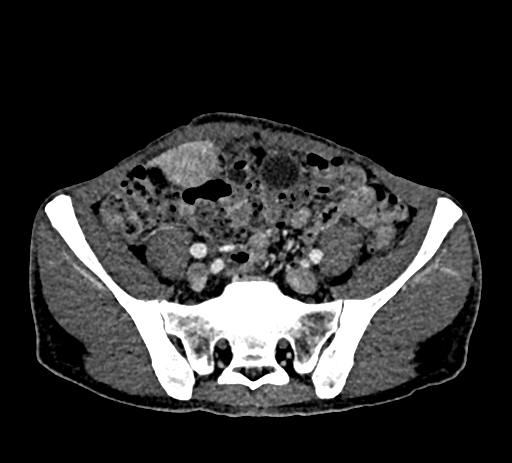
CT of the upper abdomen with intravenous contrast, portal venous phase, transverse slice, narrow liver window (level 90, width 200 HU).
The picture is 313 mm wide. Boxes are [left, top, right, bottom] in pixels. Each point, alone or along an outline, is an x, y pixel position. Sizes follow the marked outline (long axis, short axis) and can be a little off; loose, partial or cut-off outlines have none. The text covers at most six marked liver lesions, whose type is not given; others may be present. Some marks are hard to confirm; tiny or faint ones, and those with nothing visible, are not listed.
Findings: There is a mass in the liver, subcapsular. This slice passes near its lower end. Location on the image: (203, 163).
Impression: Mass in the liver.